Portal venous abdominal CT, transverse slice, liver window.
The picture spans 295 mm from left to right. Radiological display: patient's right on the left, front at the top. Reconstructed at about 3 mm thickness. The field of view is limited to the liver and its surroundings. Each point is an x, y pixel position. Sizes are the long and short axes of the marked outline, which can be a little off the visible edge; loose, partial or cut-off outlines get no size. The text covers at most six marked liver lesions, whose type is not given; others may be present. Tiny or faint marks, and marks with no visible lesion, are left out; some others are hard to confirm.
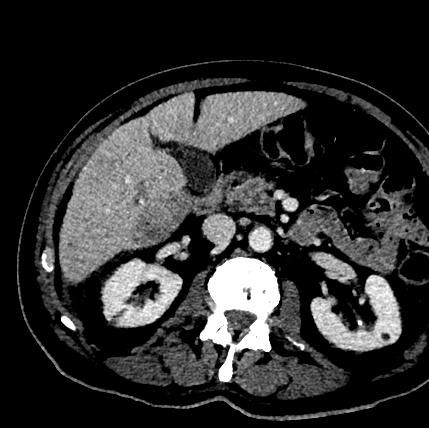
Description: Hypoattenuating lesion mainly in the right lobe, abutting the liver capsule. It is hypoattenuating to the liver parenchyma by about 25 HU (70 versus 95 HU). Location on the image: (156, 222).
IMPRESSION: Hypoattenuating lesion mainly in the right lobe on this slice.